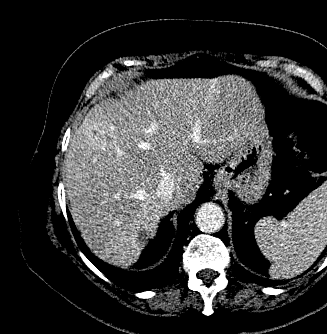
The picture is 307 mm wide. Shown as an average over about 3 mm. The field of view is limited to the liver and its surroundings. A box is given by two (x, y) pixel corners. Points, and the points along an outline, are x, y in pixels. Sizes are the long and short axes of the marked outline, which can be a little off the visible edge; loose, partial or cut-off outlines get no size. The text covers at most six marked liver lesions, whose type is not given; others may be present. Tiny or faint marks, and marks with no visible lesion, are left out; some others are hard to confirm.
Portal venous CT of the liver, axial slice, narrow liver window (level 70, width 180 HU).
There is a hypoattenuating lesion in the right hepatic lobe, toward the back, abutting the liver capsule, measuring about 14 by 13 mm. It is hypoattenuating to the liver parenchyma by about 50 HU (40 versus 90 HU). Its outline runs through (143, 229) (149, 231) (151, 233) (151, 236) (147, 241) (140, 242) (138, 240) (137, 236) (138, 232).